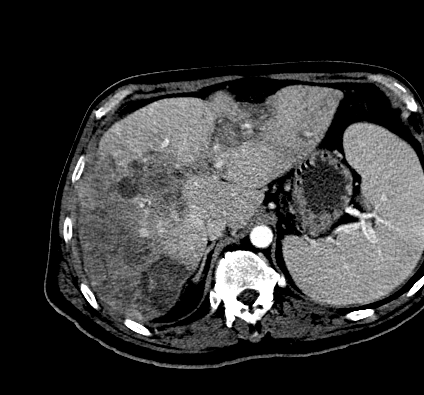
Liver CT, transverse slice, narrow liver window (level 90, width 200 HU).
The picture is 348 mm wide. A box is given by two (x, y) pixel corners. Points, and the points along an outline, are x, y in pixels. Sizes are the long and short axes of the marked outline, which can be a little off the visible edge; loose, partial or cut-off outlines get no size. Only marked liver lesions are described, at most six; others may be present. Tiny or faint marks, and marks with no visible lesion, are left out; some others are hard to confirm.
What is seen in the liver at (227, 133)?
Large hypoattenuating lesion in the left hepatic lobe. It is hypoattenuating to the liver parenchyma by about 30 HU (70 versus 100 HU). It could be a cluster of lesions or two adjacent lesions that have merged.
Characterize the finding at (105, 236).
Large hypoattenuating lesion mainly in the right lobe. It is hypoattenuating to the liver parenchyma by about 35 HU (60 versus 95 HU). It may consist of adjoining lesions.